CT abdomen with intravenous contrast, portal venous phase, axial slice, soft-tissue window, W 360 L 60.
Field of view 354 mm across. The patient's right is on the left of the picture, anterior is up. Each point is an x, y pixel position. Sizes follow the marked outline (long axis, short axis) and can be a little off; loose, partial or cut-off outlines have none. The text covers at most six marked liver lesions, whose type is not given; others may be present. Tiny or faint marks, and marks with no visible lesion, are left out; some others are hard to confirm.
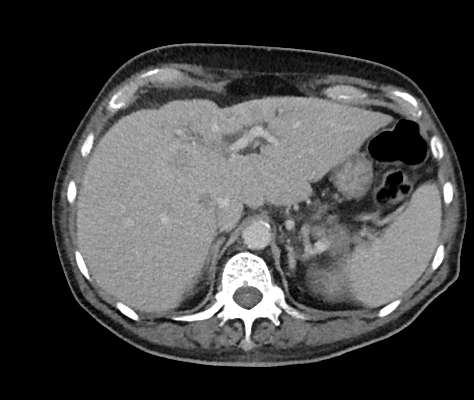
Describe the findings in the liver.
This slice shows two marked liver lesions. (1) 1.9 x 1.8 cm rounded hypoattenuating lesion in the liver, at (180, 161). (2) 1.1 x 1.0 cm rounded hypoattenuating lesion in the liver, at (205, 199).
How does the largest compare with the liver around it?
Lesion 1's attenuation is about 85 HU; the adjacent liver is about 105 HU.